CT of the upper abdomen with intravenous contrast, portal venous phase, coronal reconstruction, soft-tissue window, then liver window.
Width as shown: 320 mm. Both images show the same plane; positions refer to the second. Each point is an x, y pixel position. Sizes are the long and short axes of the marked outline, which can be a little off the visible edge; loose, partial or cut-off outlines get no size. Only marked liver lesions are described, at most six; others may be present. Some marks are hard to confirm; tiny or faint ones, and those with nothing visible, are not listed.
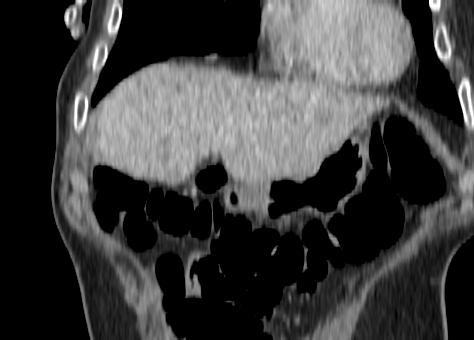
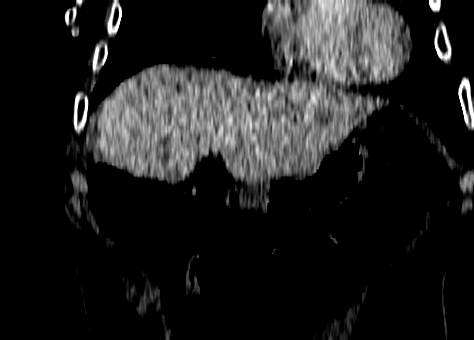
On this image: A hypoattenuating lesion is seen in the liver. It measures about 80 HU against about 115 HU in the liver around it. Location on the image: (162, 152).
Summary: Hypoattenuating lesion in the liver on this plane.